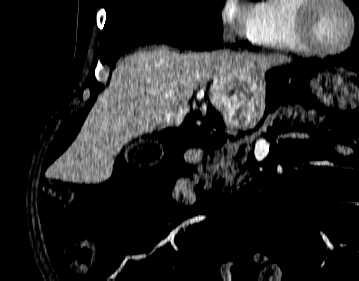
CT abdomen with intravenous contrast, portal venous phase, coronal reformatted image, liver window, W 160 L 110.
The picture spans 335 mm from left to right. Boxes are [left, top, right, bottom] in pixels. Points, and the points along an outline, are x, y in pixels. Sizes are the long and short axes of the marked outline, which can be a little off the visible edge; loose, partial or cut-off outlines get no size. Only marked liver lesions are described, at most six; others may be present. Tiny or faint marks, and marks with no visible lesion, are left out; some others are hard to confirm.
On this image: This plane shows a mildly hypoattenuating mass lesion in the left lobe, subcapsular. Its attenuation is about 110 HU; the adjacent liver is about 125 HU. It shows heterogeneous contrast enhancement, from about 85 to 140 HU. It may consist of adjoining lesions. Position: (250, 103).
Conclusion: Mildly hypoattenuating mass lesion in the left lobe.